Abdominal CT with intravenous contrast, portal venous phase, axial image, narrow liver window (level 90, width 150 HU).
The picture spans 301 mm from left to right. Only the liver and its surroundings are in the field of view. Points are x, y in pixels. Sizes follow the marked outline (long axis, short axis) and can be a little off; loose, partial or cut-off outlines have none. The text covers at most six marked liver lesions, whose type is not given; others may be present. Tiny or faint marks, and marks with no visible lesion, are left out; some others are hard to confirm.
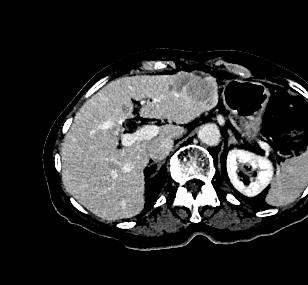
Hypoattenuating mass mostly in the left hepatic lobe, about 41 by 27 mm. Its attenuation is about 95 HU; the adjacent liver is about 115 HU.